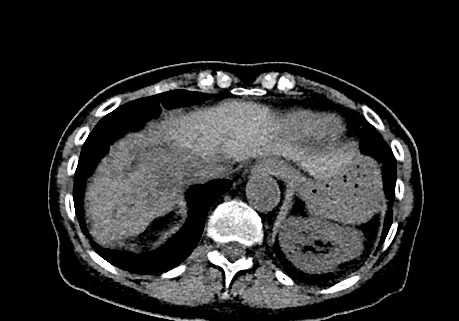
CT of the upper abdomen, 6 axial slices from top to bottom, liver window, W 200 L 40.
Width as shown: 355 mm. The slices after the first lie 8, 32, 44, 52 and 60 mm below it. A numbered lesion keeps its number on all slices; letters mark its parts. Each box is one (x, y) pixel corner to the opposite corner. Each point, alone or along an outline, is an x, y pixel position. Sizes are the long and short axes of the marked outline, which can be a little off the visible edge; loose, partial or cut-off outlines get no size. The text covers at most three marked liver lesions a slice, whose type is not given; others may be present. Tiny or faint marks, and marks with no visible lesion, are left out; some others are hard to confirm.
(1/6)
(1) A lesion is seen mainly in the right lobe. It is larger on the slices below. It could be a cluster of lesions or two adjacent lesions that have merged. It lies at (152, 157).
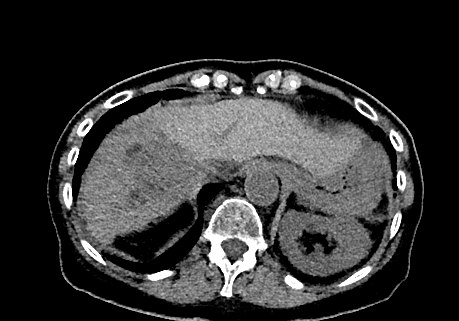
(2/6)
(1) This slice shows a lesion mainly in the right lobe. It may consist of adjoining lesions. It lies at (154, 169).
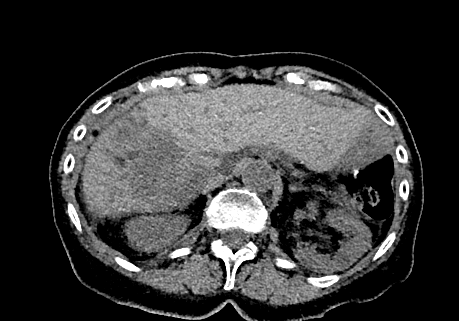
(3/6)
(1) A large lesion is seen mostly in the right hepatic lobe. Location on the image: (150, 160).
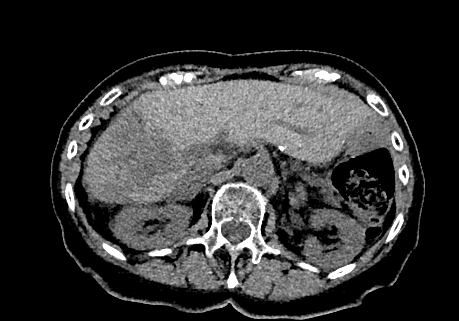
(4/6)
(1) Large mass mostly in the right hepatic lobe. It lies at (150, 160).
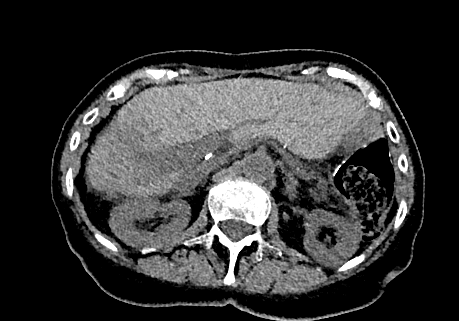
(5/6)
(1) Lobulated lesion mainly in the right lobe. It could be a cluster of lesions or two adjacent lesions that have merged. Location on the image: (151, 163).
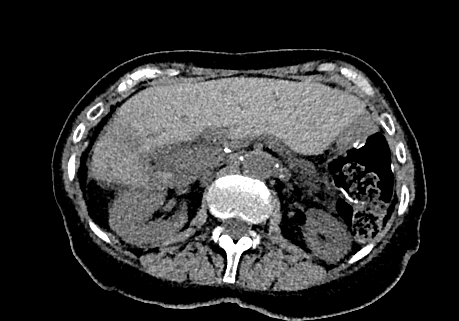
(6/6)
(1) This slice shows a focal lesion in the right lobe. This slice passes near its lower end. It lies at (161, 155).
IMPRESSION: These slices show one marked liver lesion in the right lobe.